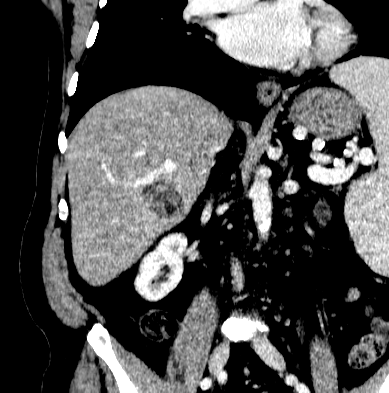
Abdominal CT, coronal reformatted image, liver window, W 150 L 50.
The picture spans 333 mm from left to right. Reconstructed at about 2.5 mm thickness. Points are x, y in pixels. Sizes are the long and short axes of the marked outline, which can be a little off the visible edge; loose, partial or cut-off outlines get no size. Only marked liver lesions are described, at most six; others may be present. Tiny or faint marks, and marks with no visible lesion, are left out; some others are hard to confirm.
- Findings: There is a hypoattenuating mass in the right lobe, measuring about 38 by 30 mm.
- Appearance: It measures about 35 HU against about 75 HU in the liver around it. It is heterogeneous, ranging from about 0 to 60 HU.
- Impression: Hypoattenuating mass in the right lobe, up to 3.8 cm here.